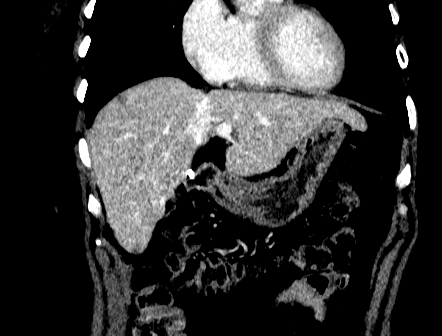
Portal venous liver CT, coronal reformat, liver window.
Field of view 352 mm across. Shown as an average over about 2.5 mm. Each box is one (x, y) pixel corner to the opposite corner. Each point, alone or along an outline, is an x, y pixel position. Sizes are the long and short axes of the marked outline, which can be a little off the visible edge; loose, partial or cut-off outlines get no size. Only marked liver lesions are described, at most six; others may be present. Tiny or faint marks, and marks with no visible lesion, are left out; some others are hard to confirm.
On this image: There is a hypoattenuating focal lesion in the right hepatic lobe, subcapsular, measuring about 7 mm. It is too small to characterize. Location on the image: (117, 95) to (125, 103).
Conclusion: Hypoattenuating focal lesion, 7 mm, in the right hepatic lobe.